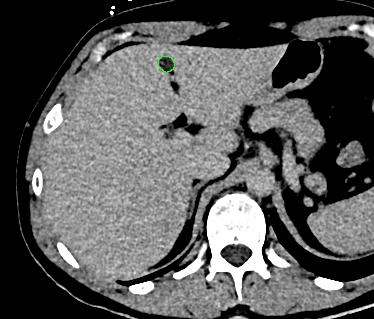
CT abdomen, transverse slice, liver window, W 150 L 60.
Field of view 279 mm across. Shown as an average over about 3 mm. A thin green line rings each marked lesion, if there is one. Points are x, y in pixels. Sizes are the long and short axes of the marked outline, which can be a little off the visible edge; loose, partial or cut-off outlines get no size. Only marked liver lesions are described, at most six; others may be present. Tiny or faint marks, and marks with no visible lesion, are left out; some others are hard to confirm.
There is a rounded hypoattenuating lesion in the liver, measuring about 12 x 10 mm. It is hypoattenuating to the liver parenchyma by about 65 HU (10 versus 75 HU). It is well defined.